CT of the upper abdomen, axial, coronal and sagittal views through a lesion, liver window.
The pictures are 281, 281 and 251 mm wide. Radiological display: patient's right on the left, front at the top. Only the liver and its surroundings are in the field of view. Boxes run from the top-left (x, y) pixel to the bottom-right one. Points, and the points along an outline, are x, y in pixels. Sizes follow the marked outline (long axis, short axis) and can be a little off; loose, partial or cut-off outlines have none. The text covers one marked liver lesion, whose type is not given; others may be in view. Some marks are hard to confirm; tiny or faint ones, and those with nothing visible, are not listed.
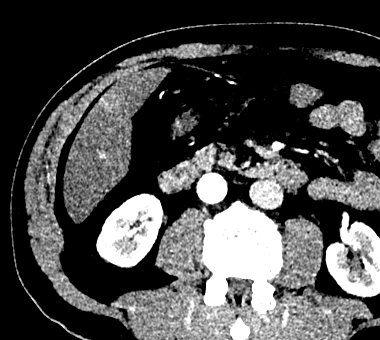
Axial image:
There is an oval focal lesion in the right lobe, measuring about 1.4 x 1.1 cm. It lies within (102, 96) to (119, 109).
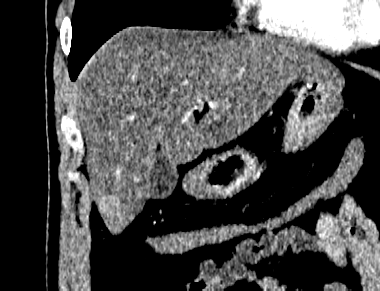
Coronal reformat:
It lies at (105, 202).
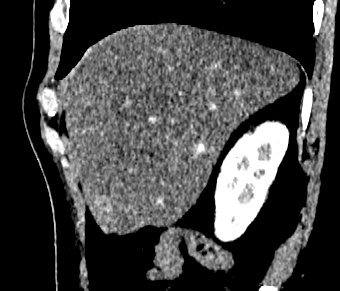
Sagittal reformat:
Position: (102, 203).
Conclusion: Oval focal lesion in the right lobe.